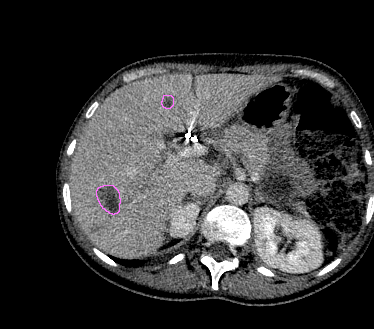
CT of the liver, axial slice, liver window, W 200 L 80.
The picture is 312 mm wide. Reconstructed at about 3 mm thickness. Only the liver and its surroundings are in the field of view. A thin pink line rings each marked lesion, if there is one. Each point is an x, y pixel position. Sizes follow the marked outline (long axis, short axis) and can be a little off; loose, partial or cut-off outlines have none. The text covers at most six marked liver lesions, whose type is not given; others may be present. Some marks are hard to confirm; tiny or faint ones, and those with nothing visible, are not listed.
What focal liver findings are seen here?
This slice shows two marked liver lesions. (1) 2.5 x 1.7 cm oval hypoattenuating lesion in the right hepatic lobe, at (108, 196). (2) 1.0 x 1.0 cm round hypoattenuating lesion in the liver, at (167, 102).
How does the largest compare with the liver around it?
Lesion 1 measures about 40 HU against about 90 HU in the liver around it.